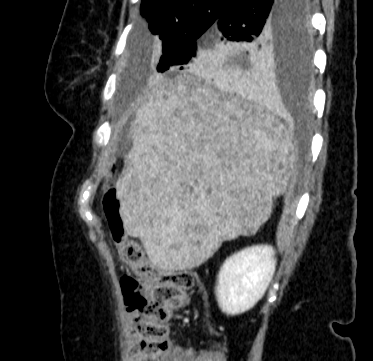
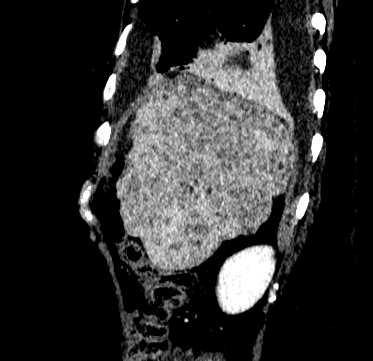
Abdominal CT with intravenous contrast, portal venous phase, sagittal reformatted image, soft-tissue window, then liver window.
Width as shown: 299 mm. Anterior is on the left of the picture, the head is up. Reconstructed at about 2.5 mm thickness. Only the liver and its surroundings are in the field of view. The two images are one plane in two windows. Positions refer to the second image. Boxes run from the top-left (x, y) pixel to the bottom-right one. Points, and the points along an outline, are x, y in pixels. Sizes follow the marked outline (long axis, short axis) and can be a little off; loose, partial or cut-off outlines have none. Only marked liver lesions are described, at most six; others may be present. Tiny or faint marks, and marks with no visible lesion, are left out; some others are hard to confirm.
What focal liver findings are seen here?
There are at least four marked areas on this plane; they are parts of at least two liver lesions. (1a) Large part with heterogeneous enhancement in the right hepatic lobe, at (259, 146). (1b) Hypoattenuating part, in the right liver lobe, at (189, 86). (1c) 17 by 11 mm oval hypoattenuating part in the right hepatic lobe, within (192, 224) to (212, 236). (2) Hypoattenuating lesion in the right hepatic lobe, at (164, 96).
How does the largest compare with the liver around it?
Part 1a may consist of adjoining lesions.